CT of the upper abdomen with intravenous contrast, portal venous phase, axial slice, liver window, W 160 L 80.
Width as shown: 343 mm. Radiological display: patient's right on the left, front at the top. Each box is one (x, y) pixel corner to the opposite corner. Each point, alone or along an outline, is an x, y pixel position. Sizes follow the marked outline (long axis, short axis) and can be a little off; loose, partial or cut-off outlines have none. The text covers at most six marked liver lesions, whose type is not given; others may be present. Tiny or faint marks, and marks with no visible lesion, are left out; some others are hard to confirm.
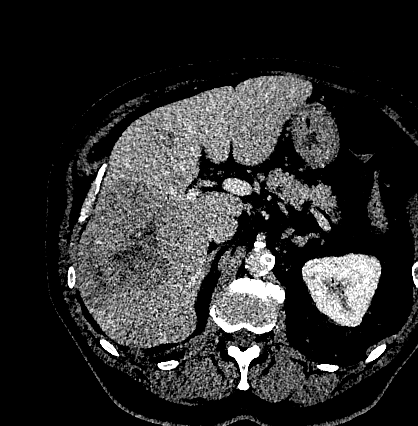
- Findings: This slice shows a large faintly hypoattenuating lesion mainly in the right lobe.
- Appearance: It is hypoattenuating to the liver parenchyma by about 10 HU (70 versus 80 HU).
- Position: It lies at (138, 267).
- Impression: Large faintly hypoattenuating lesion mainly in the right lobe.